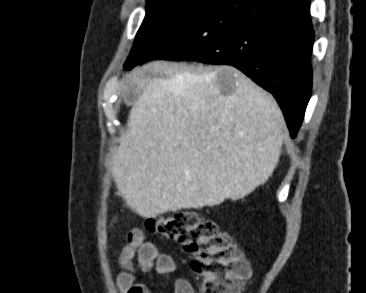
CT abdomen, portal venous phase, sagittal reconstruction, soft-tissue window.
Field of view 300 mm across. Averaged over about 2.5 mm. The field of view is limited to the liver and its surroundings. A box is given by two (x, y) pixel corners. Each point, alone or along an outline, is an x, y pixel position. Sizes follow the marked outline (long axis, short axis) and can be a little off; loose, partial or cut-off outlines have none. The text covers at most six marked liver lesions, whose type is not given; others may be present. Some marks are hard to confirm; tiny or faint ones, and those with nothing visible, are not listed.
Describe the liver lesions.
A hypoattenuating, poorly enhancing lesion is seen in the liver, subcapsular; it measures about 2.4 x 2.1 cm on this plane.
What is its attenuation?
It is hypoattenuating to the liver parenchyma by about 55 HU (55 versus 110 HU).
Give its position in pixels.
Location on the image: (212, 68)-(238, 95).